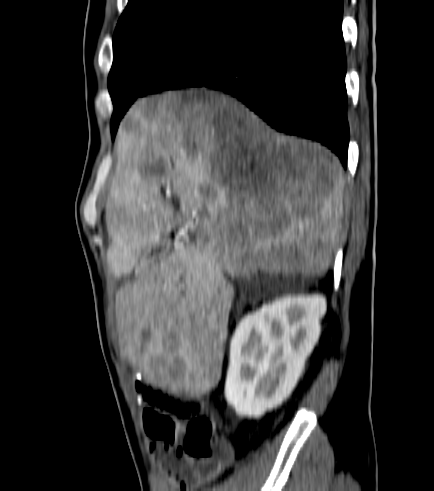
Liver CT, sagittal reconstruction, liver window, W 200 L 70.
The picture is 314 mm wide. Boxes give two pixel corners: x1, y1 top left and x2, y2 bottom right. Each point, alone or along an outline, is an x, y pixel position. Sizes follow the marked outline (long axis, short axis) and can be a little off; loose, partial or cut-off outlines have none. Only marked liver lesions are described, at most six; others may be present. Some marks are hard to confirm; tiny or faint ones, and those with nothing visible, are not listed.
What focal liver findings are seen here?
At least four marked liver lesions are seen on this plane. (1) Large hypoattenuating mass lesion, in the right hepatic lobe, subcapsular, at (268, 184). (2) Mildly hypoattenuating mass lesion in the right hepatic lobe, at (299, 256). (3) Lobulated hypoattenuating mass lesion, 36 by 14 mm overall, in the right hepatic lobe, within x1=164 y1=332 x2=185 y2=380. (4) Hypoattenuating lesion, 18 by 10 mm, in the right liver lobe, within x1=139 y1=329 x2=152 y2=352.
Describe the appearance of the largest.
Lesion 1 measures about 50 HU against about 80 HU in the liver around it. It could be a cluster of lesions or two adjacent lesions that have merged.